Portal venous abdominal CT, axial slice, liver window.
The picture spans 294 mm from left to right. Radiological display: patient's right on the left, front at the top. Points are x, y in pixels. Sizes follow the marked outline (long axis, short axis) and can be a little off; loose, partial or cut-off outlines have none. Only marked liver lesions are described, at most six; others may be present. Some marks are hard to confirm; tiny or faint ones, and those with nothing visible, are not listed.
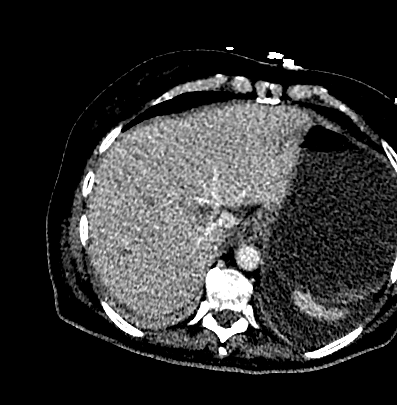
Description: Rounded hypoattenuating focal lesion in the liver. This slice passes near its upper end. It is hypoattenuating to the liver parenchyma by about 35 HU (65 versus 100 HU). Location on the image: (202, 213).
Summary: Rounded hypoattenuating focal lesion in the liver.